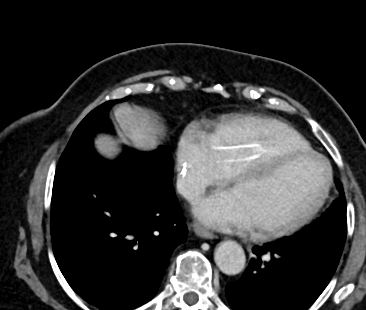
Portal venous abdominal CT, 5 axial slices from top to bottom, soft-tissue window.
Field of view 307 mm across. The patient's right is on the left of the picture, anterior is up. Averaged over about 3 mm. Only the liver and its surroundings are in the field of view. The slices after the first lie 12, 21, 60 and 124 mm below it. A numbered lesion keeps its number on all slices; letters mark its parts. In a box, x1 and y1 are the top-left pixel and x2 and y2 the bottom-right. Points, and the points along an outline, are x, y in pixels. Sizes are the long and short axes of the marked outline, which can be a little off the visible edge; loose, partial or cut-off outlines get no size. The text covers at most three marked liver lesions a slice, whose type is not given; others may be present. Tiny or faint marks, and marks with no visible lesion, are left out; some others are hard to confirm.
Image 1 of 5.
(1) Hypoattenuating lesion in the liver, subcapsular. It is larger on the slices below. Its attenuation is about 70 HU; the adjacent liver is about 90 HU. Position: (137, 112).
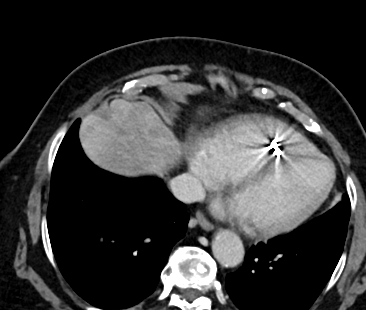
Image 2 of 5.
(2) Poorly enhancing, hypoattenuating lesion in the liver, about 10 by 7 mm. It measures about 55 HU against about 85 HU in the liver around it. Location on the image: x1=116 y1=128 x2=126 y2=135.
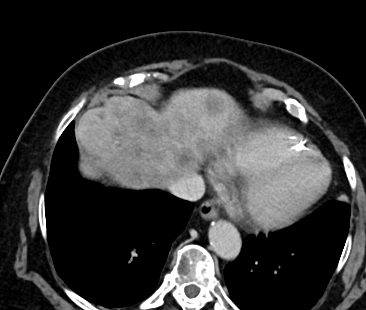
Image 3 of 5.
This slice shows at least eight marked areas, which belong to at least six liver lesions. (1a) Slightly hypoattenuating part, in the liver, at (145, 123). This slice passes near its upper end. (1b) Round hypoattenuating part, in the left hepatic lobe, at (215, 104). It is larger on the slices below. (3a) Poorly enhancing, hypoattenuating part, 19 by 17 mm, in the left hepatic lobe, within x1=175 y1=150 x2=195 y2=169. Part 1a's attenuation is about 75 HU; the adjacent liver is about 90 HU.
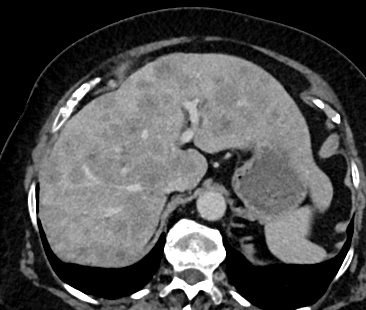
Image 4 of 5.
This slice shows at least eight marked areas, which belong to at least six liver lesions. (1a) Large faintly hypoattenuating part in the liver, at (153, 108). (1b) Large mildly hypoattenuating part in the left liver lobe, abutting the liver capsule, at (242, 94). (1c) Hypoattenuating part, in the right liver lobe, posteriorly, subcapsular, at (109, 256). Part 1a is hypoattenuating to the liver parenchyma by about 15 HU (80 versus 95 HU). It could be a cluster of lesions or two adjacent lesions that have merged.
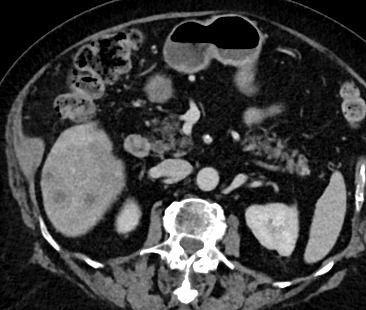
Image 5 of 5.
This slice shows at least three marked liver lesions. (4) Slightly hypoattenuating lesion, in the right liver lobe, abutting the liver capsule, at (100, 149). (5) Lobulated hypoattenuating mass in the right lobe, at (57, 196). (6) 14 by 12 mm hypoattenuating, poorly enhancing lesion in the right liver lobe, within x1=83 y1=193 x2=98 y2=206. Lesion 4 measures about 75 HU against about 90 HU in the liver around it.
Conclusion: More than 15 liver lesions are marked in the scan in both lobes.